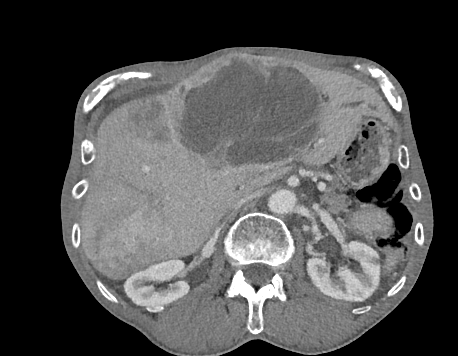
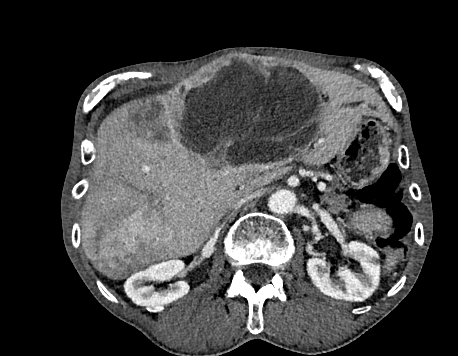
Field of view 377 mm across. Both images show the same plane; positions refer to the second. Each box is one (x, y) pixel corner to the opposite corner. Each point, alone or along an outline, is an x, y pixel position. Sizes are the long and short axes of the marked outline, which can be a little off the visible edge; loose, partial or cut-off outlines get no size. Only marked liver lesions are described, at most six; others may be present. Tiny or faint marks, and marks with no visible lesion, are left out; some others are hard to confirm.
Abdominal CT with intravenous contrast, portal venous phase, transverse slice, soft-tissue window, then liver window.
On this image: This slice shows three marked areas, which belong to two liver lesions. (1a) 120 x 89 mm oval hypoattenuating part mostly in the left hepatic lobe, within (177, 57) to (320, 169). (1b) Round hypoattenuating part, 39 x 34 mm, mainly in the right lobe, within (129, 97) to (169, 142). (2) Hypoattenuating lesion, in the right liver lobe, at (96, 244). Part 1a measures about 30 HU against about 90 HU in the liver around it.
Summary: Multiple liver lesions in both lobes, up to 12.0 cm here. All are hypoattenuating to the liver.